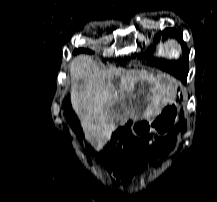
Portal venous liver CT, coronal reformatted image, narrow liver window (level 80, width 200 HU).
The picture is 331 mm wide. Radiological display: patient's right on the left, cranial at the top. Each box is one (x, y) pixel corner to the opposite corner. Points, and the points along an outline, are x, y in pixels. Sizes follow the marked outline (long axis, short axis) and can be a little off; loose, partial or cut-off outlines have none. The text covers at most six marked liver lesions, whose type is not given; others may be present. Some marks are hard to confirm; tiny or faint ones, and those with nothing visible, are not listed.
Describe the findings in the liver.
There are six marked areas on this plane; they are parts of four liver lesions. (1a) Large hypoattenuating, poorly enhancing part in the left hepatic lobe, at (121, 103). (2) 24 x 17 mm oval hypoattenuating lesion in the liver, within (75, 77) to (85, 92). (3) Hypoattenuating focal lesion, 17 x 14 mm, in the left lobe, within (159, 76) to (169, 86). (1b) Mildly hypoattenuating part, 20 x 10 mm, in the liver, within (88, 135) to (98, 146). (4) Hypoattenuating, poorly enhancing lesion in the left hepatic lobe, at (149, 72). (1c) Slightly hypoattenuating part in the liver, at (96, 121).
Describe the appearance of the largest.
Part 1a is hypoattenuating to the liver parenchyma by about 35 HU (60 versus 95 HU). It could be a cluster of lesions or two adjacent lesions that have merged.